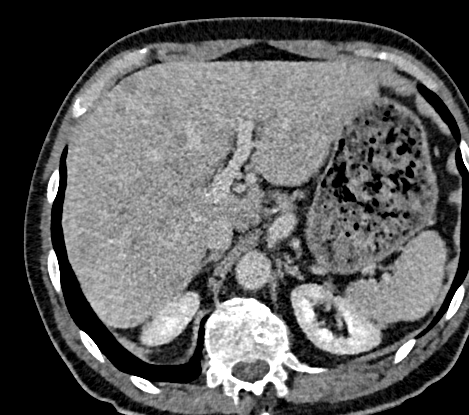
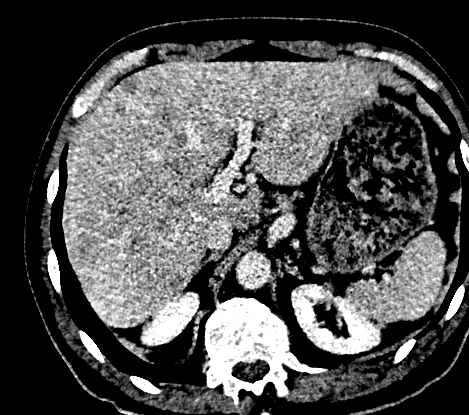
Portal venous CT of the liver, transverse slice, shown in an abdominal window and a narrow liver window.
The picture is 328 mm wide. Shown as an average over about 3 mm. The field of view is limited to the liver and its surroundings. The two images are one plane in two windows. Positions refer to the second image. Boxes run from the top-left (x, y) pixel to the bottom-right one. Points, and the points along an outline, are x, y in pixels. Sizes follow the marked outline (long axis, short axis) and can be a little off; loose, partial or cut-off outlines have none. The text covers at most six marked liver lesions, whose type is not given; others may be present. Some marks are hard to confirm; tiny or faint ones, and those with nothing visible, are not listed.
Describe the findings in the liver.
There are at least ten marked areas on this slice; they are parts of at least seven liver lesions. (1a) Large lobulated part with heterogeneous contrast enhancement mostly in the right hepatic lobe, at (135, 216). (2a) Round hypoattenuating part, 1.6 x 1.4 cm, in the liver, within (156, 103) to (175, 125). (3) Hypoattenuating focal lesion, in the right liver lobe, at (86, 240). (4) Hypoattenuating lesion, in the left hepatic lobe, at (278, 79). (5) Hypoattenuating lesion, 0.9 cm, in the liver, within (175, 133) to (186, 144). (6) Hypoattenuating lesion, 0.8 cm, in the liver, within (125, 82) to (135, 92). Lesions 5 and 6 are too small to characterize.
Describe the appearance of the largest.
Part 1a could be a cluster of lesions or two adjacent lesions that have merged.